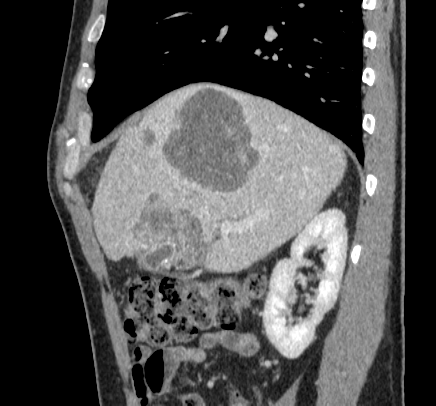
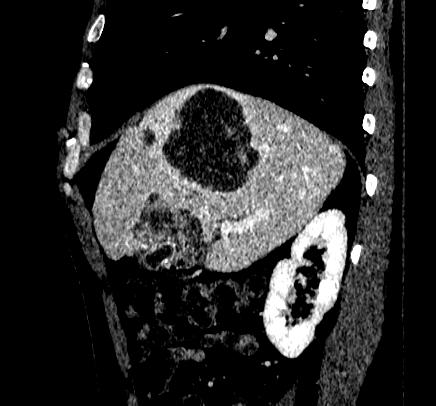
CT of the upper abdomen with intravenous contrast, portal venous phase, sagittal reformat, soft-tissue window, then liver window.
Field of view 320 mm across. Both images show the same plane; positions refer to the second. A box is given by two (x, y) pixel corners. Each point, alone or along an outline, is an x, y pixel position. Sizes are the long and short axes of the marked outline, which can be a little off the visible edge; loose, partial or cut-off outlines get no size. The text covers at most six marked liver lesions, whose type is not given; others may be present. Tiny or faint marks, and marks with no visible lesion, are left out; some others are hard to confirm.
There are three marked areas on this plane; they are parts of two liver lesions. (1a) 78 by 63 mm hypoattenuating part in the liver, within (164, 89)-(257, 191). (1b) Large hypoattenuating part, in the liver, at (159, 223). (2) Ovoid poorly enhancing, hypoattenuating lesion, 13 by 10 mm, in the liver, within (142, 129)-(154, 145). Part 1a is hypoattenuating to the liver parenchyma by about 90 HU (35 versus 125 HU). It is well circumscribed.